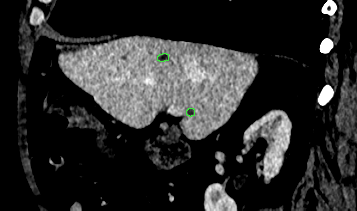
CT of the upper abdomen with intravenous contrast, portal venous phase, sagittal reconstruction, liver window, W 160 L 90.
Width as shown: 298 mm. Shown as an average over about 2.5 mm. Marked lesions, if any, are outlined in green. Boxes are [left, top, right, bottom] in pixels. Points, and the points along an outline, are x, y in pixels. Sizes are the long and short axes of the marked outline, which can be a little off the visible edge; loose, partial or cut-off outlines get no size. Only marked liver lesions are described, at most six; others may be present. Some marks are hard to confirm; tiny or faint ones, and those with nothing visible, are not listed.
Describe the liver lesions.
Two marked liver lesions are seen on this plane. (1) Hypoattenuating lesion, 9 by 5 mm, in the liver, at (163, 57). (2) 6 mm hypoattenuating focal lesion in the liver, at (190, 112). Both are too small to characterize.